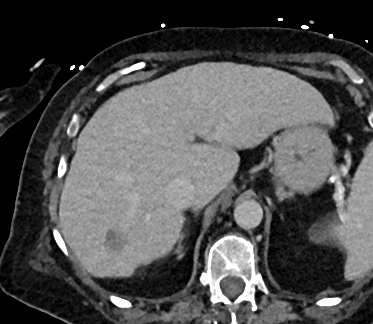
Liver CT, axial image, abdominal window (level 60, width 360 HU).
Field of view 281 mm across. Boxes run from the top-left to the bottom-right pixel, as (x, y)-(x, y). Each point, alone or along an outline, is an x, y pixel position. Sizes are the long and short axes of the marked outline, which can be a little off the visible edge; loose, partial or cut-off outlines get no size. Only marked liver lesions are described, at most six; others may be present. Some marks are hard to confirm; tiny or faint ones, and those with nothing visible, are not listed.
This slice shows a hypoattenuating lesion in the right lobe, toward the back, about 19 by 18 mm. Its attenuation is about 55 HU; the adjacent liver is about 95 HU. Its edge follows (111, 229) (120, 230) (127, 235) (128, 242) (119, 251) (111, 251) (105, 246) (105, 235) (107, 231).